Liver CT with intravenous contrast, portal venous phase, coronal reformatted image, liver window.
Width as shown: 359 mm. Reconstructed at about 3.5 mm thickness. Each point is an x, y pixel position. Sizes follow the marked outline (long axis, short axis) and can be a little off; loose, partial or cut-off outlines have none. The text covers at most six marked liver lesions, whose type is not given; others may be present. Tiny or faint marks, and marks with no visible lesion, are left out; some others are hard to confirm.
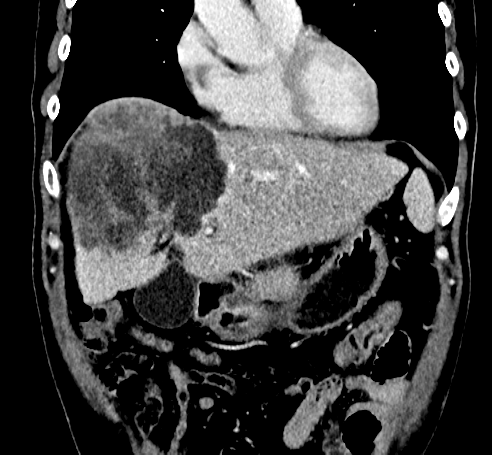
{"findings": "This plane shows a large hypoattenuating lesion mostly in the right hepatic lobe, abutting the liver capsule.", "appearance": "It is hypoattenuating to the liver parenchyma by about 45 HU (45 versus 90 HU). It enhances only in part, measuring from about 20 to 75 HU.", "position": "(139, 170).", "impression": "Large hypoattenuating lesion mostly in the right hepatic lobe on this plane."}